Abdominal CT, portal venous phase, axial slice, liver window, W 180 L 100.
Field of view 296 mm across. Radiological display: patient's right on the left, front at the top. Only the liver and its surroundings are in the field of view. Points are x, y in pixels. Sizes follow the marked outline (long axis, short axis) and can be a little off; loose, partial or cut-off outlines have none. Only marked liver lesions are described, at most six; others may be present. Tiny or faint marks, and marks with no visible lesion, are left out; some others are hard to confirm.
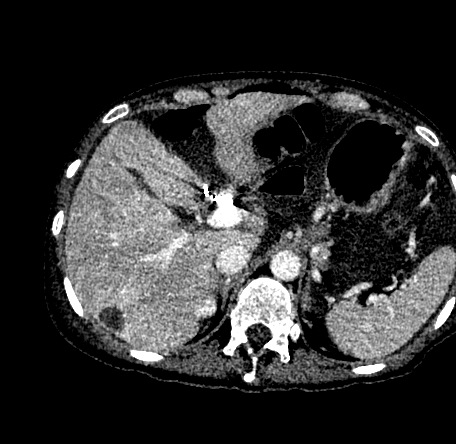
There is a hypoattenuating, poorly enhancing focal lesion in the right lobe, toward the back, measuring about 1.7 x 1.4 cm. It measures about 45 HU against about 120 HU in the liver around it. It is well circumscribed.